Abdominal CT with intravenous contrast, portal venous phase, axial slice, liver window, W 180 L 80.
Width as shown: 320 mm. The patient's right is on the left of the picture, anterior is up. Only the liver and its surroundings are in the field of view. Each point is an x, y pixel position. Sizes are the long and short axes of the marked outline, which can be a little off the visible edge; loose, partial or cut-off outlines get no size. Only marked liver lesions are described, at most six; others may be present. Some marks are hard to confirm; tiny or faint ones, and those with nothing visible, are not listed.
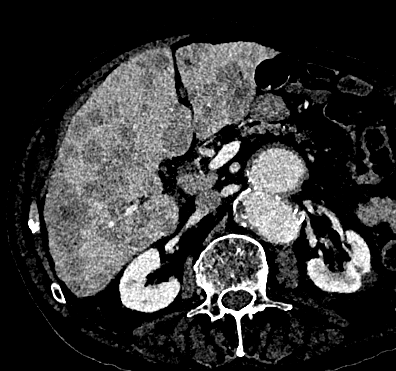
This slice shows at least five marked areas that join into one lesion outside it. (1a) Large hypoattenuating part, mainly in the right lobe, subcapsular, at (67, 211). (1b) Large lobulated hypoattenuating part in the left liver lobe, at (226, 97). (1c) Lobulated hypoattenuating part in the liver, at (151, 62). (1d) 2.2 x 2.0 cm round hypoattenuating part in the liver, at (177, 140). (1e) 2.3 x 1.8 cm ovoid hypoattenuating part in the left liver lobe, abutting the liver capsule, at (188, 57). Part 1a's attenuation is about 75 HU; the adjacent liver is about 95 HU. It may consist of adjoining lesions.